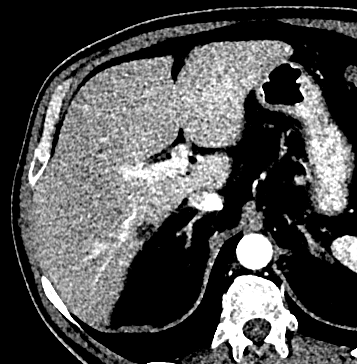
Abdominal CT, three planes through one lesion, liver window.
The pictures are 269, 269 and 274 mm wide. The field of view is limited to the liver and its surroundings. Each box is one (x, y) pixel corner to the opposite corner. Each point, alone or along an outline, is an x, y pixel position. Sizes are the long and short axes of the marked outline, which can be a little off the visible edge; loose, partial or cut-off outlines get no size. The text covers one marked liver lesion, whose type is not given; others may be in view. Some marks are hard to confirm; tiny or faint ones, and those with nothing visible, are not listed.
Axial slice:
This slice shows a hypoattenuating focal lesion in the right lobe, subcapsular, about 16 by 11 mm. Its attenuation is about 5 HU; the adjacent liver is about 80 HU. It is well defined. Its bounding box is (136, 222) to (154, 238).
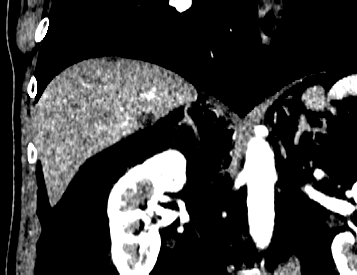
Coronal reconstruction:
15 by 12 mm. Location on the image: (136, 111) to (154, 126).
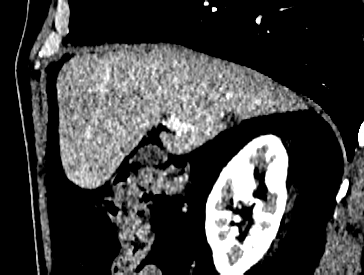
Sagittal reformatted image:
13 by 12 mm. It lies within (222, 111) to (238, 126).
IMPRESSION: The lesion has a longest axial diameter of 16 mm over all slices, spans 12 mm from top to bottom and holds about 1.1 mL.